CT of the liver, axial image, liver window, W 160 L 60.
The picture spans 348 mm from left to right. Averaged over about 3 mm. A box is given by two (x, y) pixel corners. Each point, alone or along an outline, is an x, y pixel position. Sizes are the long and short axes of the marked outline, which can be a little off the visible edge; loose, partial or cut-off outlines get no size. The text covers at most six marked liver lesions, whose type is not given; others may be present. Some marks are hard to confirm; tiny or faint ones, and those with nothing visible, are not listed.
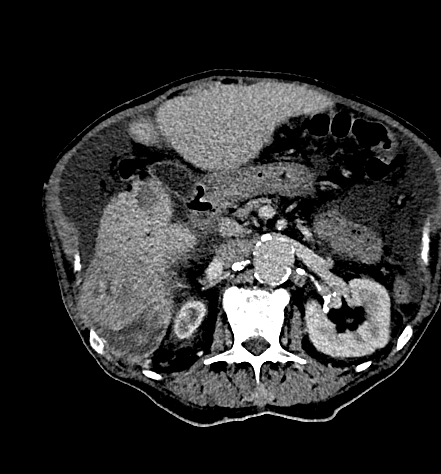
{"findings": "This slice shows at least two marked liver lesions. (1) Hypoattenuating lesion in the right hepatic lobe, posteriorly, at (140, 337). It is larger on the slices above. (2) Rounded hypoattenuating lesion, 22 by 20 mm, in the right liver lobe, within (135, 183)-(159, 210).", "appearance": "Lesion 1's attenuation is about 30 HU; the adjacent liver is about 55 HU.", "impression": "Multiple liver lesions in the right lobe."}